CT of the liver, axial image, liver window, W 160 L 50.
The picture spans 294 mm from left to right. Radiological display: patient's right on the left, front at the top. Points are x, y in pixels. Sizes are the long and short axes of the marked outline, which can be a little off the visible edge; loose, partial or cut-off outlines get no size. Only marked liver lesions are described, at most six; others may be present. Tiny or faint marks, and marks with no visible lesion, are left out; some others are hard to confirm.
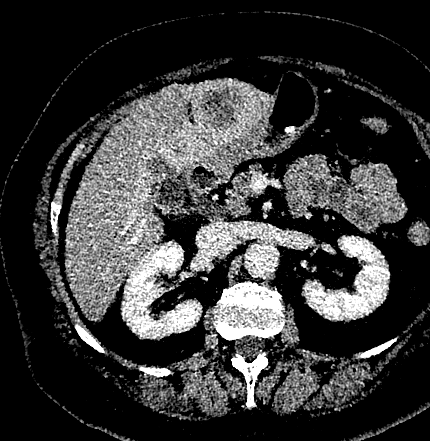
Description: Two focal liver lesions are marked on this slice. (1) 3.4 x 3.0 cm round hypoattenuating lesion in the left lobe, at (221, 108). (2) 1.8 x 1.5 cm rounded hypoattenuating lesion in the liver, at (158, 168). Lesion 1's attenuation is about 40 HU; the adjacent liver is about 70 HU.
IMPRESSION: Two liver lesions, the largest 3.4 cm on this slice.